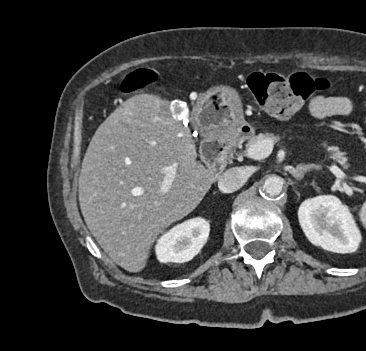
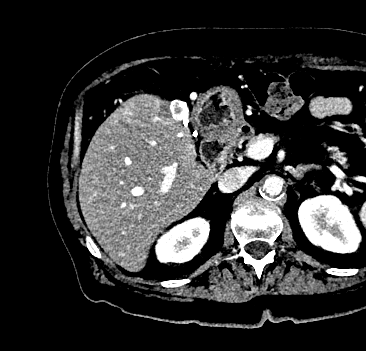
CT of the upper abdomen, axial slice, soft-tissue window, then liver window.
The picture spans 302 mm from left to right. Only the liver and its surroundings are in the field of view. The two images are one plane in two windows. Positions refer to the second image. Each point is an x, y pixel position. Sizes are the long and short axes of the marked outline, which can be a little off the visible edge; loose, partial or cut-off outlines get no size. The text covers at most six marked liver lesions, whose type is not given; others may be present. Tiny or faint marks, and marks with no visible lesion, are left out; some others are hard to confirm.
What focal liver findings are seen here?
There is a lobulated hyperattenuating lesion in the liver, abutting the liver capsule, measuring about 25 by 15 mm overall.
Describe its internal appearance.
Its attenuation is about 105 HU; the adjacent liver is about 75 HU. It could be a cluster of lesions or two adjacent lesions that have merged. A markedly hyperattenuating focus of over 300 HU lies within it.